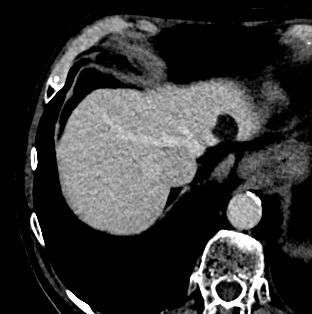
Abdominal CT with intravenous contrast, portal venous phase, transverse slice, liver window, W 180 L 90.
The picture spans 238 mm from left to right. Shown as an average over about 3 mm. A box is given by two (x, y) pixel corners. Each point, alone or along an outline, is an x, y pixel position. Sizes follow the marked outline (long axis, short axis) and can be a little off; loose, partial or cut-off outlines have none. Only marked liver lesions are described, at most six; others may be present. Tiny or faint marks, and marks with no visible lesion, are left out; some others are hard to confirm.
Findings: A rounded hypoattenuating lesion is seen in the left lobe, subcapsular; it measures about 22 x 20 mm on this slice. Its attenuation is about 10 HU; the adjacent liver is about 110 HU. It is well circumscribed. It lies within (212, 114)-(237, 141).
IMPRESSION: Rounded hypoattenuating lesion, 2.2 cm, in the left lobe.